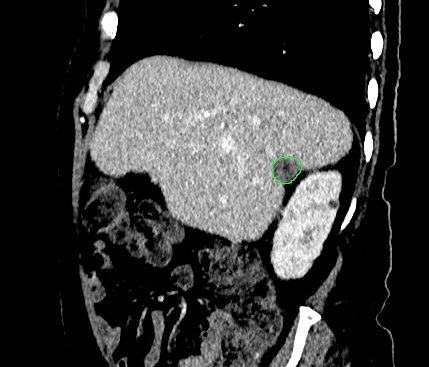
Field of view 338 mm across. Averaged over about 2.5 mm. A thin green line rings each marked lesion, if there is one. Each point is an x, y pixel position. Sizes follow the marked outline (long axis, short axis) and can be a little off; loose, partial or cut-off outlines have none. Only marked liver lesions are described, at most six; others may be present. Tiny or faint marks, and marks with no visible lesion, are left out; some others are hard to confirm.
CT of the upper abdomen, portal venous phase, sagittal reformatted image, liver window, W 150 L 50.
{"findings": "A rounded poorly enhancing, hypoattenuating lesion is seen in the right lobe, posteriorly, abutting the liver capsule; it measures about 2.2 x 2.0 cm on this plane.", "appearance": "Its attenuation is about 35 HU; the adjacent liver is about 75 HU.", "impression": "Rounded poorly enhancing, hypoattenuating lesion in the right lobe, 2.2 cm on this plane."}